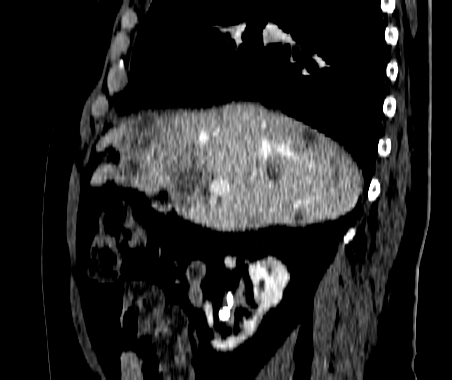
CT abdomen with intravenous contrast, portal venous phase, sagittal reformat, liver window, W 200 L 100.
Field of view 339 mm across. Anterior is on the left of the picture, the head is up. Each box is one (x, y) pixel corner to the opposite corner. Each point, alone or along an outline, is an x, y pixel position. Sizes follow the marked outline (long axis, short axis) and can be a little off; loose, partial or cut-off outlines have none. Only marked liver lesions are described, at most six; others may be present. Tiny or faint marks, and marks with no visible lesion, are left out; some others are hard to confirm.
Findings: This plane shows seven marked areas, which belong to six liver lesions. (1a) Hypoattenuating part in the liver, at (146, 139). (1b) Hypoattenuating part, 46 x 32 mm, in the liver, within (167, 152) to (208, 211). (2) Poorly enhancing, hypoattenuating focal lesion, 15 x 12 mm, in the right lobe, posteriorly, subcapsular, within (301, 128) to (316, 147). (3) Hypoattenuating lesion, 14 x 11 mm, in the right liver lobe, within (267, 164) to (280, 179). (4) Hypoattenuating focal lesion, in the right lobe, at (253, 220). (5) Hypoattenuating, poorly enhancing lesion, 10 x 7 mm, in the right liver lobe, toward the back, within (294, 212) to (303, 223). Part 1a is hypoattenuating to the liver parenchyma by about 25 HU (75 versus 100 HU). It enhances unevenly, from about 40 to 110 HU.
IMPRESSION: Multiple liver lesions. All are hypoattenuating to the liver.